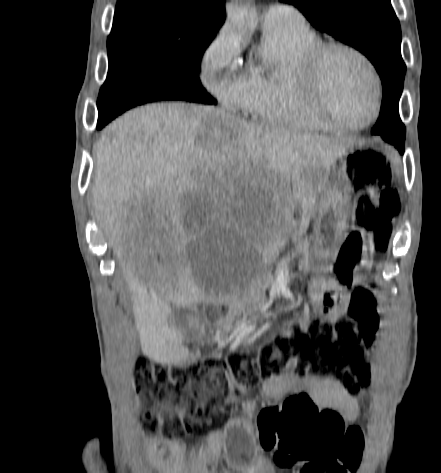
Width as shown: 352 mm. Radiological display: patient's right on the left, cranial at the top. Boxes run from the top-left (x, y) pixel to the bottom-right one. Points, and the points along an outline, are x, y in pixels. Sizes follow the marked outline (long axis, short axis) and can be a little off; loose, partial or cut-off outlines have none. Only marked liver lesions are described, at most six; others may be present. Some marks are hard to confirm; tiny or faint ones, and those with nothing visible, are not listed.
CT of the upper abdomen with intravenous contrast, portal venous phase, coronal reformat, abdominal window (level 60, width 360 HU).
Findings: This plane shows at least three marked areas, which belong to at least two liver lesions. (1a) Large hypoattenuating, poorly enhancing part, in the liver, at (212, 236). (1b) 42 x 35 mm rounded hypoattenuating part mostly in the left hepatic lobe, within (194, 110) to (243, 154). (2) Rounded hypoattenuating lesion, 23 x 21 mm, in the left hepatic lobe, within (301, 163) to (326, 189). Part 1a measures about 55 HU against about 90 HU in the liver around it.
Impression: Multiple liver lesions in both lobes. All are hypoattenuating to the liver.